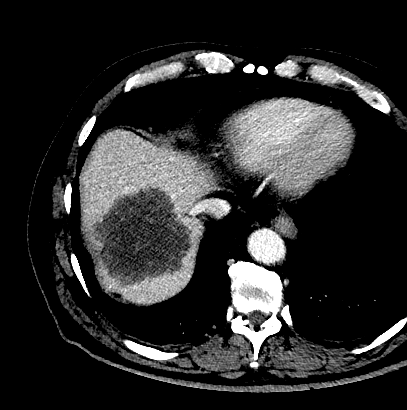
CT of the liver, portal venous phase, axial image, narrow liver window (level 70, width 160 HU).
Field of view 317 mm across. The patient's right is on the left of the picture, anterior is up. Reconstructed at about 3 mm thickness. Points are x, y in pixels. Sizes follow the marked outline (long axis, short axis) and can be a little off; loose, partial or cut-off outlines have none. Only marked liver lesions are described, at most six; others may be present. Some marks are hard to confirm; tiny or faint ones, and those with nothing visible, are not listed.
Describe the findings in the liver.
Hypoattenuating lesion in the right lobe, about 79 x 73 mm.
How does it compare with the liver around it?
Its attenuation is about 25 HU; the adjacent liver is about 95 HU.